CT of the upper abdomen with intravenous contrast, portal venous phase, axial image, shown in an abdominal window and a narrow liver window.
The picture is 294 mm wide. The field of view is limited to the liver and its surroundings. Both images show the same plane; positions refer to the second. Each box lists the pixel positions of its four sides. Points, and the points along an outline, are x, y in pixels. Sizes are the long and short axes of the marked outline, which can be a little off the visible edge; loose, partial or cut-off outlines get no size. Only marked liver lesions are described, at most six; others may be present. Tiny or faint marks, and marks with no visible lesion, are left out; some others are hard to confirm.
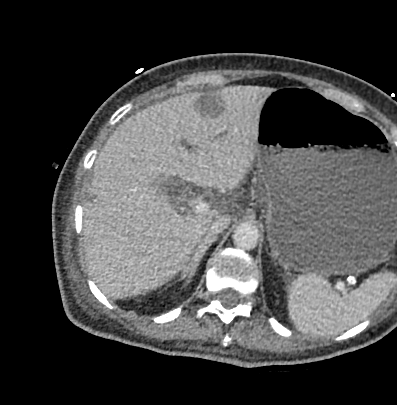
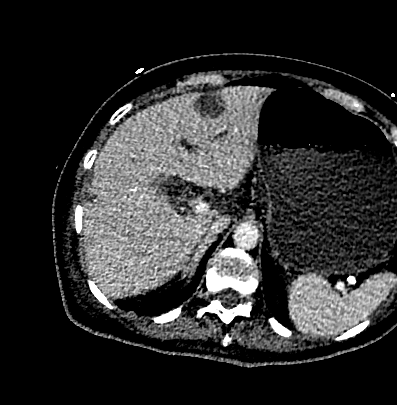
- Findings: This slice shows at least two marked liver lesions. (1) 24 x 22 mm rounded hypoattenuating lesion in the left lobe, outline (207, 87) (213, 87) (217, 89) (224, 102) (224, 110) (217, 117) (203, 116) (195, 108) (195, 101) (197, 97). (2) Hypoattenuating lesion, 8 x 5 mm, in the right lobe, within left=87, top=195, right=96, bottom=201. Lesion 2 is too small to characterize.
- Appearance: Lesion 1 measures about 35 HU against about 95 HU in the liver around it. Its margin is well defined.
- Impression: Multiple liver lesions in both lobes, up to 2.4 cm here.